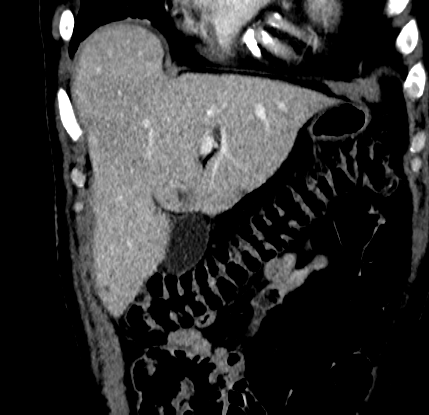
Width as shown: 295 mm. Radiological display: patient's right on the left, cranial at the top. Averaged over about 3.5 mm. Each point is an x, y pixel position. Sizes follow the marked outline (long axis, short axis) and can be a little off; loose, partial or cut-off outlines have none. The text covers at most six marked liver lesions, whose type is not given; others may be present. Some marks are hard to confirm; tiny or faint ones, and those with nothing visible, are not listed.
Portal venous CT of the liver, coronal reformat, narrow liver window (level 80, width 200 HU).
Description: This plane shows a hypoattenuating lesion in the liver, about 15 by 14 mm. Its attenuation is about 60 HU; the adjacent liver is about 95 HU.
IMPRESSION: Hypoattenuating lesion, 1.5 cm, in the liver.